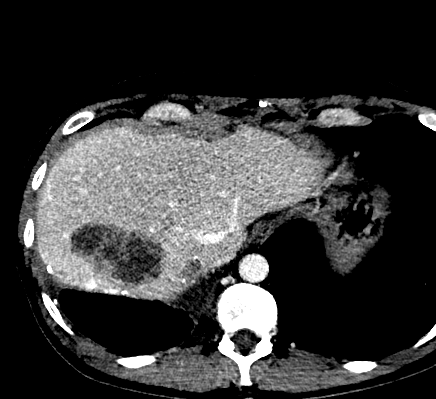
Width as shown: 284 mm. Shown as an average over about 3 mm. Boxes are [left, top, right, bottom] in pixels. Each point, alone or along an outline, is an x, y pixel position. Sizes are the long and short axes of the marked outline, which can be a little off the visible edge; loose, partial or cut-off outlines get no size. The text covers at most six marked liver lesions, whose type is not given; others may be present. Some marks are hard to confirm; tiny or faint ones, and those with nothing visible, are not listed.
Portal venous abdominal CT, transverse slice, narrow liver window (level 90, width 160 HU).
On this image: This slice shows two marked liver lesions. (1) 6.3 x 3.7 cm hypoattenuating lesion in the right liver lobe, outline 86,224 114,226 128,232 144,234 157,242 163,252 161,269 158,276 136,285 121,286 107,276 99,273 90,261 74,252 71,246 71,236 73,233 78,228. (2) Hypoattenuating lesion, 1.2 x 1.0 cm, in the liver, outline 193,261 199,263 200,270 196,276 188,277 184,274 184,269 187,264. Lesion 1 is hypoattenuating to the liver parenchyma by about 65 HU (50 versus 115 HU). It enhances only in part, measuring from about 30 to 85 HU.
Impression: Two liver lesions, the largest 6.3 cm on this slice.